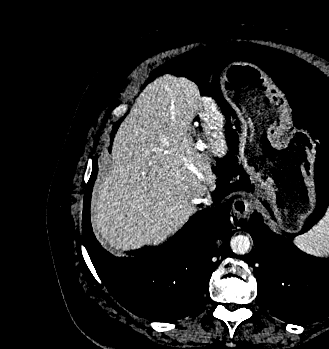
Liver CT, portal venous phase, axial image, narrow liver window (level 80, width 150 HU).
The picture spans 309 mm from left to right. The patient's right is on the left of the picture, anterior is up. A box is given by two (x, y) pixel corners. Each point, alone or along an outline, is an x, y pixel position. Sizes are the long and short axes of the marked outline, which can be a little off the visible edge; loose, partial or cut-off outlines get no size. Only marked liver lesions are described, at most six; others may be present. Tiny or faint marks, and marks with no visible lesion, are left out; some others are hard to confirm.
FINDINGS: No liver lesion is outlined on this slice. Liver attenuation is about 100 HU.